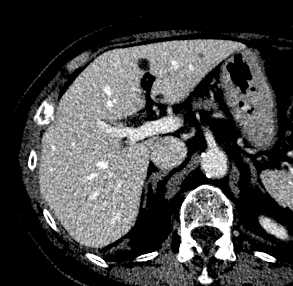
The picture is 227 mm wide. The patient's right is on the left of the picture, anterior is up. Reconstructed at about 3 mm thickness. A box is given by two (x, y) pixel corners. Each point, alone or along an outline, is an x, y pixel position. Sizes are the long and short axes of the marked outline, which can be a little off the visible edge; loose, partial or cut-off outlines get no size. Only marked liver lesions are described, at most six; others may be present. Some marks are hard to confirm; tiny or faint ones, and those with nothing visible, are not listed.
Portal venous abdominal CT, axial image, liver window, W 180 L 100.
FINDINGS: Three focal liver lesions are marked on this slice. (1) Hypoattenuating lesion, 10 by 9 mm, in the liver, within (138, 59)-(148, 69). (2) Hypoattenuating lesion, 5 mm, in the liver, within (158, 95)-(162, 99). (3) 3 mm hypoattenuating lesion in the left hepatic lobe, within (199, 54)-(202, 56). Lesions 2 and 3 are too small to characterize. Lesion 1 measures about 20 HU against about 125 HU in the liver around it. It is well circumscribed.
Impression: Three liver lesions, the largest 1.0 cm on this slice. All are hypoattenuating to the liver.